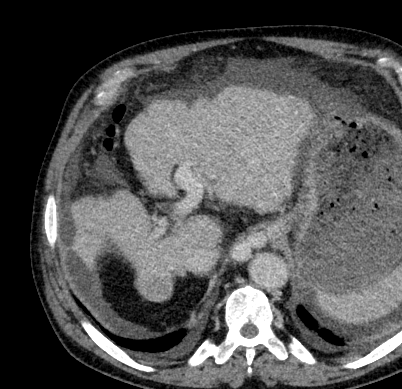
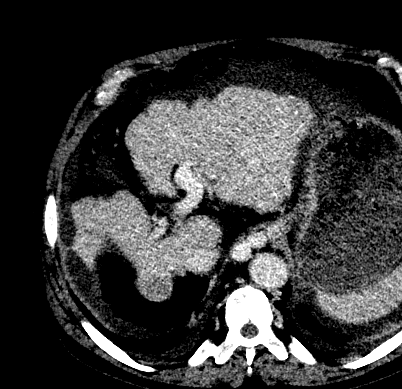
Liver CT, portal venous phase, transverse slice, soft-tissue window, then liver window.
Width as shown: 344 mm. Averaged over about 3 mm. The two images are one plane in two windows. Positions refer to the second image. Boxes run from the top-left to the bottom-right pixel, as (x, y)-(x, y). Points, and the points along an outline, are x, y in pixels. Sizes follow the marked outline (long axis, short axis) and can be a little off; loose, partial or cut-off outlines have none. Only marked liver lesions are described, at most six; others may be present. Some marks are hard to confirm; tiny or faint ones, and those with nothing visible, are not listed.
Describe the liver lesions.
There is a hypoattenuating lesion in the liver.
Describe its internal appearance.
It is hypoattenuating to the liver parenchyma by about 25 HU (75 versus 100 HU).
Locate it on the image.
It lies at (156, 285).